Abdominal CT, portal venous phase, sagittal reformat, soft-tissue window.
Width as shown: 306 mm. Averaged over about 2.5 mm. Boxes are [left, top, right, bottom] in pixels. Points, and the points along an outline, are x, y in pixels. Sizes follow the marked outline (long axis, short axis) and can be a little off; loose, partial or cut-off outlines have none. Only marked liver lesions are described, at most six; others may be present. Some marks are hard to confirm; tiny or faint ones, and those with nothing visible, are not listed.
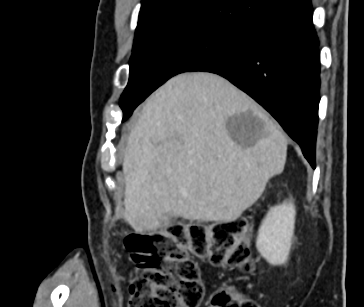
FINDINGS: Hypoattenuating lesion in the right lobe, toward the back, about 36 by 32 mm. It measures about 40 HU against about 95 HU in the liver around it. It is well circumscribed. Its outline runs through 248,110 257,115 263,121 266,134 251,147 243,148 233,141 229,136 226,130 225,123 227,118 230,115.
Impression: Hypoattenuating lesion, 3.6 cm, in the right lobe.